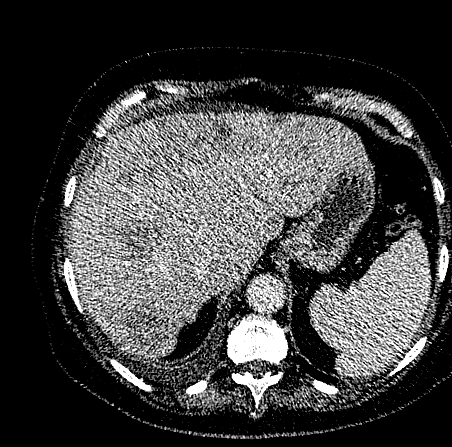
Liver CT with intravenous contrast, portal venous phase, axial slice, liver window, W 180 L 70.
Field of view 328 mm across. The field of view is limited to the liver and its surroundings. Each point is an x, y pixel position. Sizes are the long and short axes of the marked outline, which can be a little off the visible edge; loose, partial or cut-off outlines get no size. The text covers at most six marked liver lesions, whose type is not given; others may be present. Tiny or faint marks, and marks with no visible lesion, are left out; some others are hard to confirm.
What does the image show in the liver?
At least four marked liver lesions are seen on this slice. (1) 31 x 26 mm round hypoattenuating mass lesion in the right lobe, at (138, 242). (2) Hypoattenuating lesion in the right liver lobe, toward the back, at (146, 317). (3) Hypoattenuating, poorly enhancing focal lesion, in the left hepatic lobe, at (221, 131). It is larger on the slices above. (4) Hypoattenuating lesion in the right hepatic lobe, at (127, 178). This slice passes near its upper end.
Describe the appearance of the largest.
Lesion 1 is hypoattenuating to the liver parenchyma by about 20 HU (70 versus 90 HU).